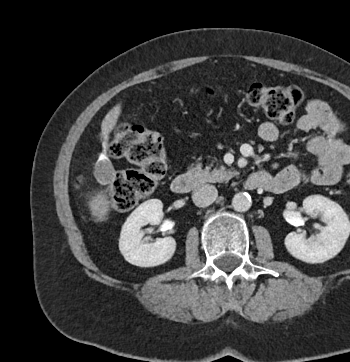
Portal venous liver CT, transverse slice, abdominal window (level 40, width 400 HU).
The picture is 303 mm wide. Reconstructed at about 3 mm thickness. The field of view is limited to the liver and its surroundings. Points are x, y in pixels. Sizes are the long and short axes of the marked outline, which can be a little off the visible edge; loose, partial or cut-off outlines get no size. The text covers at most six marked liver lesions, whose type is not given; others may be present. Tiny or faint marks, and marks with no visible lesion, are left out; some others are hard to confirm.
On this image: There is a lesion in the right lobe, measuring about 1.9 x 1.4 cm.
Summary: Lesion in the right lobe, 1.9 cm on this slice.